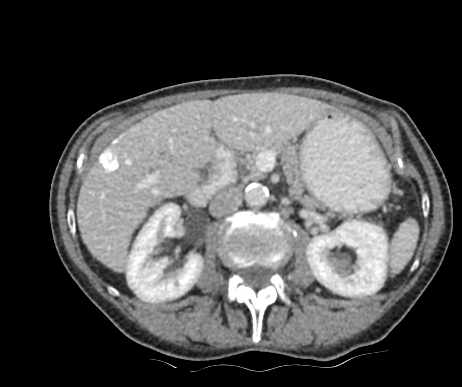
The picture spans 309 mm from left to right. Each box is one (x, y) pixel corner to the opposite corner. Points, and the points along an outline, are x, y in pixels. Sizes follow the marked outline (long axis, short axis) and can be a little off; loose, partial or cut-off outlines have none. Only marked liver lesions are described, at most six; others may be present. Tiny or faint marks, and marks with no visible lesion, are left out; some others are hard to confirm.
CT of the upper abdomen, portal venous phase, axial image, soft-tissue window, W 400 L 50.
Findings: A markedly hyperattenuating focal lesion is seen in the right liver lobe; it measures about 14 by 12 mm on this slice. Outline: 105,151 112,152 117,159 117,165 112,170 106,170 100,164 100,156.
Summary: Markedly hyperattenuating focal lesion in the right liver lobe, up to 1.4 cm here.